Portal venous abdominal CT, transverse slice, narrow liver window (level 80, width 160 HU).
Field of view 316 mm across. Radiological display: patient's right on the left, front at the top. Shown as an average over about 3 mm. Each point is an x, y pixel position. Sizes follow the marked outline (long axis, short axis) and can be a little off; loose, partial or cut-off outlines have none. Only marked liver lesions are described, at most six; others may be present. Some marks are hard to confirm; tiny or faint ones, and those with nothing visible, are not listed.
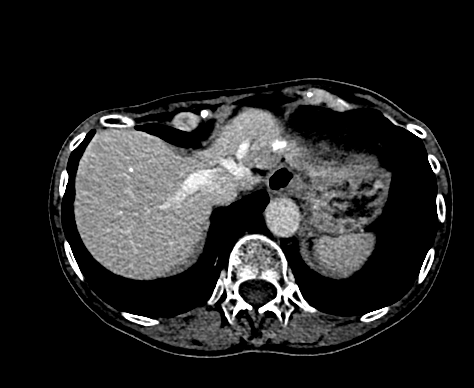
Findings: Hyperattenuating lesion in the left lobe, about 7 x 5 mm. Location on the image: (279, 145).
Conclusion: Hyperattenuating lesion, 7 mm, in the left lobe.